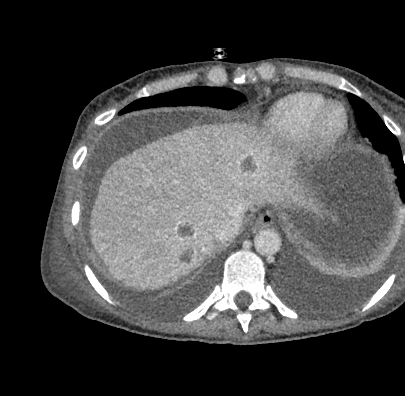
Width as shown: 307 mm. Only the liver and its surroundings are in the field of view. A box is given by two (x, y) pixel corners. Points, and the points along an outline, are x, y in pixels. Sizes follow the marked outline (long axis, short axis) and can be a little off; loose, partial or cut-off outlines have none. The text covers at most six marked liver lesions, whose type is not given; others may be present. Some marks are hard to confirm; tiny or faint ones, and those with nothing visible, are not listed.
Liver CT, portal venous phase, transverse slice, abdominal window (level 60, width 360 HU).
FINDINGS: This slice shows three marked liver lesions. (1) 12 by 12 mm rounded hypoattenuating, poorly enhancing lesion in the left hepatic lobe, outline (247, 157) (250, 157) (252, 159) (255, 166) (255, 168) (251, 171) (244, 171) (241, 166) (242, 161). (2) 12 by 9 mm hypoattenuating lesion in the right hepatic lobe, outline (184, 224) (188, 224) (192, 227) (193, 232) (191, 235) (181, 235) (179, 233) (179, 227). (3) 11 by 8 mm poorly enhancing, hypoattenuating focal lesion in the right lobe, toward the back, outline (187, 250) (191, 251) (192, 253) (191, 259) (187, 262) (182, 261) (180, 259) (180, 256). Lesion 1 measures about 55 HU against about 120 HU in the liver around it. It is well defined.
Conclusion: Three liver lesions in both lobes, the largest 1.2 cm on this slice. All are hypoattenuating to the liver.